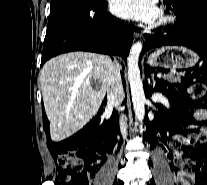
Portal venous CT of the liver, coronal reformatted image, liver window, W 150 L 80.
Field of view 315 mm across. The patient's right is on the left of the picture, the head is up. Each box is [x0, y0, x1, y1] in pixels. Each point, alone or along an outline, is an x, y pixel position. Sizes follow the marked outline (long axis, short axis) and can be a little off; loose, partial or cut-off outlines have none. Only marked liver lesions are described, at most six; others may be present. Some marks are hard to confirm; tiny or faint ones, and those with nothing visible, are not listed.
On this image: There is a hypoattenuating focal lesion in the right hepatic lobe, measuring about 24 by 20 mm. It is hypoattenuating to the liver parenchyma by about 45 HU (70 versus 115 HU). Its outline runs through 91,77 94,77 95,79 99,79 101,80 101,82 102,83 101,84 101,87 99,89 99,90 97,91 93,90 93,89 90,86 90,79.
Conclusion: Hypoattenuating focal lesion, 2.4 cm, in the right hepatic lobe.